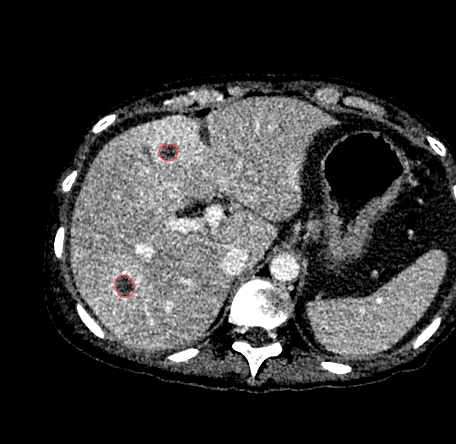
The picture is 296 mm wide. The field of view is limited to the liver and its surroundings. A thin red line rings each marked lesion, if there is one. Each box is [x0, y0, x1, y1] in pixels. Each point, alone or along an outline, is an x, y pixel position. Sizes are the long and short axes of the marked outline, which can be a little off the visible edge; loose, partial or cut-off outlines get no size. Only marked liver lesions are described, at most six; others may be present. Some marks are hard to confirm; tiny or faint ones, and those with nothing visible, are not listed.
CT of the liver, portal venous phase, axial image, liver window, W 180 L 100.
- Findings: This slice shows two marked liver lesions. (1) 1.4 x 1.1 cm rounded hypoattenuating, poorly enhancing focal lesion in the right hepatic lobe, posteriorly, at (124, 285). (2) Round poorly enhancing, hypoattenuating focal lesion, 1.2 x 1.0 cm, in the liver, at (168, 152).
- Appearance: Lesion 1 measures about 50 HU against about 125 HU in the liver around it. Its margin is well defined.
- Impression: Multiple liver lesions, up to 1.4 cm here.